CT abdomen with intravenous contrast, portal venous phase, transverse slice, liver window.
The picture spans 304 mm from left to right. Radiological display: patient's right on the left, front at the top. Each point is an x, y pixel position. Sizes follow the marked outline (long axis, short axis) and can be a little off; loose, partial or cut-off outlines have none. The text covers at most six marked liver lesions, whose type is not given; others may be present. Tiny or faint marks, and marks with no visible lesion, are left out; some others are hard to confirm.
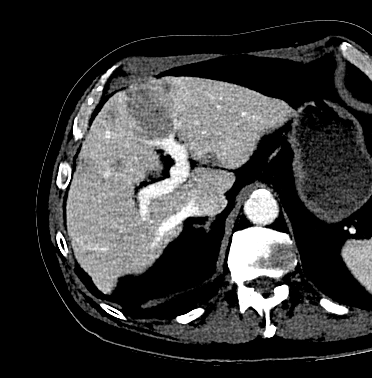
This slice shows at least four marked liver lesions. (1) 52 x 42 mm hypoattenuating mass lesion mainly in the right lobe, at (148, 105). (2) 12 x 10 mm rounded hypoattenuating focal lesion in the liver, at (211, 159). (3) 11 x 10 mm rounded hypoattenuating lesion in the right liver lobe, anteriorly, at (111, 113). (4) Hypoattenuating lesion in the right liver lobe, at (119, 164). Lesion 1's attenuation is about 85 HU; the adjacent liver is about 115 HU.